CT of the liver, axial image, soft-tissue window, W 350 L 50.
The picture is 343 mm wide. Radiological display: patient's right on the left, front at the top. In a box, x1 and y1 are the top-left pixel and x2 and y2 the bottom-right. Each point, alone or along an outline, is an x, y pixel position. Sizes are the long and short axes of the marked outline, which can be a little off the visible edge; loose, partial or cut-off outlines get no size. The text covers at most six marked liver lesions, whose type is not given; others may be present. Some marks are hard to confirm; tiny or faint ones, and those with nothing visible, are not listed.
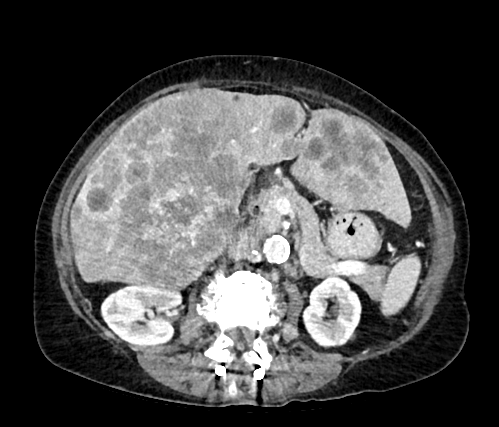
On this image: This slice shows at least four marked areas that join into one lesion outside it. (1a) 13.9 x 9.9 cm hypoattenuating part in the liver, within x1=87 y1=94 x2=243 y2=290. (1b) Hypoattenuating part in the left hepatic lobe, 7.3 x 4.8 cm overall, outline 332,119 349,135 360,132 374,139 387,157 377,164 377,189 362,200 330,189 333,176 319,161 304,158 300,150 291,155 282,151 285,141 303,147 319,137 322,124. (1c) Hypoattenuating part, 2.3 x 1.9 cm, in the left hepatic lobe, outline 288,103 293,104 296,108 298,119 297,125 289,132 277,133 271,129 271,119 273,112 275,109. (1d) Hypoattenuating part in the right hepatic lobe, at (101, 228). Part 1a is hypoattenuating to the liver parenchyma by about 30 HU (95 versus 125 HU). Its attenuation is heterogeneous, from about 60 to 150 HU.